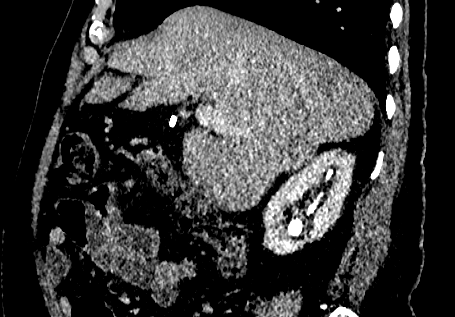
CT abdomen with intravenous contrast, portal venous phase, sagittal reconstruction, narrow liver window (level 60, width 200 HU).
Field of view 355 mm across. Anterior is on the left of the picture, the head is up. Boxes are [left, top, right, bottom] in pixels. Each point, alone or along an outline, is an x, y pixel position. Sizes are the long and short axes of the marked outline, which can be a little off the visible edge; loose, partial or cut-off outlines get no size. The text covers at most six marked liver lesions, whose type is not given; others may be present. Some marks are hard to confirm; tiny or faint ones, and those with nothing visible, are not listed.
On this image: A focal lesion with heterogeneous enhancement is seen in the right hepatic lobe. It is partially enhancing, ranging from about 20 to 105 HU. Position: (293, 152).
Summary: Focal lesion with heterogeneous enhancement in the right hepatic lobe.